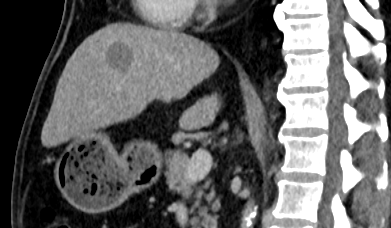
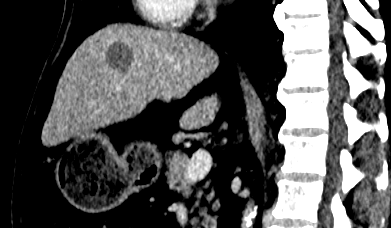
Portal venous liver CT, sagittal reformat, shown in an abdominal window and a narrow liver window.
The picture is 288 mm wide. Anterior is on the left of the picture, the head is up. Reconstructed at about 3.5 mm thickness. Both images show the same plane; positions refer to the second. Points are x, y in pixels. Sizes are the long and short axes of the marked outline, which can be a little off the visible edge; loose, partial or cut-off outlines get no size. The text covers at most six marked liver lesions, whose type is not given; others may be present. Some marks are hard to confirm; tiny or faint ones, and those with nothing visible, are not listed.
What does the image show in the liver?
There is a round hypoattenuating, poorly enhancing lesion in the left lobe, measuring about 24 by 20 mm.
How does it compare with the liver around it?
It measures about 45 HU against about 85 HU in the liver around it.